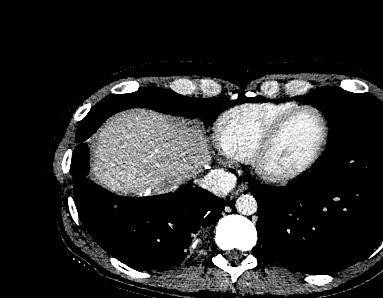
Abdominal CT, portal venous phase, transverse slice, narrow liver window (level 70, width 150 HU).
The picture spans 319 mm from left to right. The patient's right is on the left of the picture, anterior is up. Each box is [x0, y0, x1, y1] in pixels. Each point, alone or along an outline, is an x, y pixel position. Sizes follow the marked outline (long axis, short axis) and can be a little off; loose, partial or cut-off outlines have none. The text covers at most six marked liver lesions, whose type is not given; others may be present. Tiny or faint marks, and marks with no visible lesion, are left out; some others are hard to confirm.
Description: This slice shows an ovoid hypoattenuating lesion in the right hepatic lobe, toward the back. This slice passes near its upper end. It is hypoattenuating to the liver parenchyma by about 25 HU (60 versus 85 HU). It lies at (165, 185).
Conclusion: Ovoid hypoattenuating lesion in the right hepatic lobe.